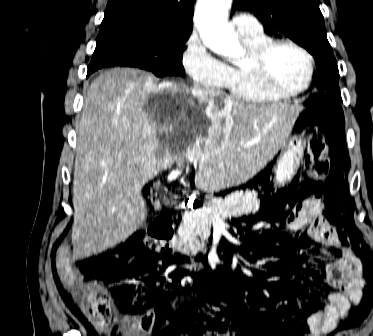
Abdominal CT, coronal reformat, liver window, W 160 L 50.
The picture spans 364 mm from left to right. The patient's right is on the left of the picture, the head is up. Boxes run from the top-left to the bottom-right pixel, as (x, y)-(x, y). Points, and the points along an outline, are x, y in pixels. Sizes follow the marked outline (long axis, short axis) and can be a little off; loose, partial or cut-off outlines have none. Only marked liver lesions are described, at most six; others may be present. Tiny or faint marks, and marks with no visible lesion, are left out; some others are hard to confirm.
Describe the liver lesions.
There is a hypoattenuating lesion mainly in the left lobe, measuring about 92 x 80 mm.
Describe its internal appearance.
Its attenuation is about 40 HU; the adjacent liver is about 80 HU. Its attenuation is heterogeneous, from about 20 to 100 HU.
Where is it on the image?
It lies within (143, 84)-(230, 157).